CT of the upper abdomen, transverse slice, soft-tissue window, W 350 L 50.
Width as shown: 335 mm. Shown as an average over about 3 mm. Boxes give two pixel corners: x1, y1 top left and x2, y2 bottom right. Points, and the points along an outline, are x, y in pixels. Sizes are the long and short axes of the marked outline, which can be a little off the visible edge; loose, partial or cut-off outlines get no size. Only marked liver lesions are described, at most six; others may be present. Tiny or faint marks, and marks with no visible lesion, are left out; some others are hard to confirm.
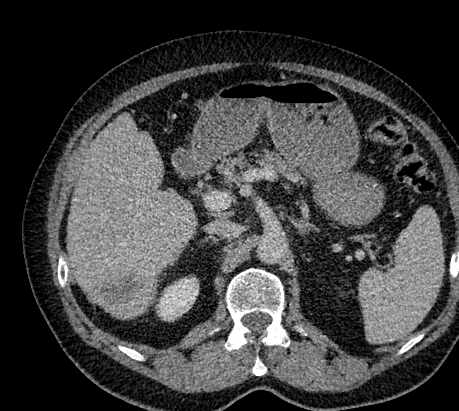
- Findings: There is a hypoattenuating lesion in the right liver lobe, toward the back. This slice passes near its lower end.
- Appearance: It measures about 40 HU against about 75 HU in the liver around it.
- Position: (114, 293).
- Impression: Hypoattenuating lesion in the right liver lobe.